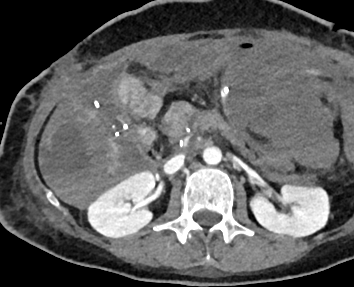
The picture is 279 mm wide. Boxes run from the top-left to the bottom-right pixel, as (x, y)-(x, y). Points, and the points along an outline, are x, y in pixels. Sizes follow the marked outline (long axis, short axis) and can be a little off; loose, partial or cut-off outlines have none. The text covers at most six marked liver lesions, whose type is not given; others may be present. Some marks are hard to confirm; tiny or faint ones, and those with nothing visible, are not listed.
Abdominal CT with intravenous contrast, portal venous phase, axial image, abdominal window (level 60, width 360 HU).
{"findings": "There is an ovoid lesion in the right hepatic lobe, subcapsular, measuring about 8.1 x 5.8 cm.", "appearance": "It is partially enhancing, ranging from about 20 to 70 HU.", "position": "(40, 105)-(112, 204).", "impression": "Ovoid lesion, 8.1 cm, in the right hepatic lobe."}